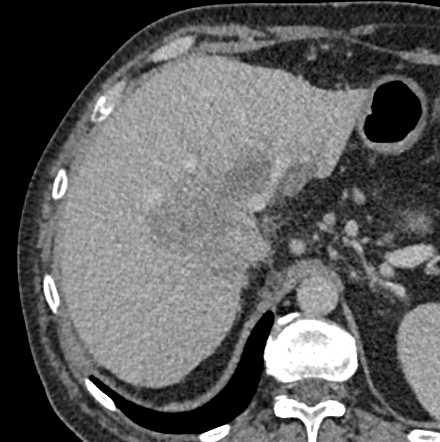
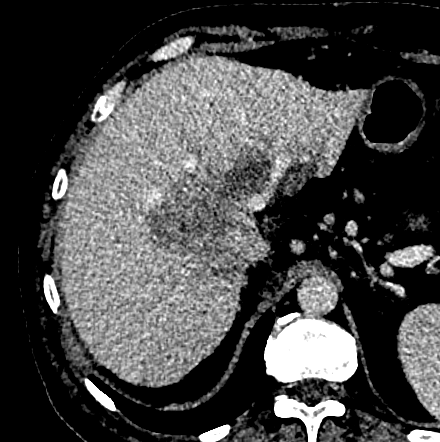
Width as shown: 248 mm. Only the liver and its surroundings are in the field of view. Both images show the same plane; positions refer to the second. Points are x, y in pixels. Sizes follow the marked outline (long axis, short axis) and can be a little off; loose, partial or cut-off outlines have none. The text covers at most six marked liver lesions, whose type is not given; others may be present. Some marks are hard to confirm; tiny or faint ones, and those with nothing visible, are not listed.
CT abdomen, axial image, shown in an abdominal window and a narrow liver window.
Findings: There is a large hypoattenuating mass lesion in the liver, abutting the liver capsule. It is hypoattenuating to the liver parenchyma by about 30 HU (65 versus 95 HU). It is heterogeneous, ranging from about 30 to 105 HU. Its outline is notched, as when neighboring lesions touch. Location on the image: (197, 219).
Summary: Large hypoattenuating mass lesion in the liver.